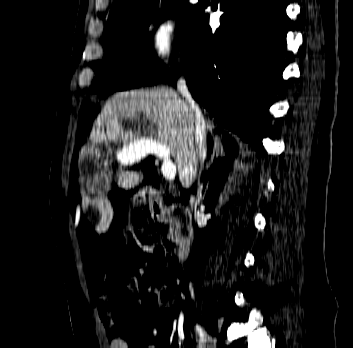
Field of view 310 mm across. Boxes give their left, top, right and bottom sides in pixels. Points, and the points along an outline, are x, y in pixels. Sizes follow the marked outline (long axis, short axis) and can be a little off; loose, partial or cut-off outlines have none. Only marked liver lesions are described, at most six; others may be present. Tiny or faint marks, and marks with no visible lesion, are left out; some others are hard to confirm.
Liver CT, sagittal reformatted image, liver window.
{"findings": "There are three marked areas on this plane; they are parts of two liver lesions. (1a) Hypoattenuating part in the left liver lobe, subcapsular, at (99, 169). (1b) 3.3 x 2.2 cm hypoattenuating part in the liver, outline (136, 111) (143, 111) (144, 114) (147, 114) (147, 116) (150, 117) (151, 120) (153, 120) (153, 122) (156, 125) (156, 130) (153, 136) (138, 136) (138, 134) (134, 133) (133, 130) (124, 130) (120, 120) (124, 120) (125, 117) (133, 117). (2) Ovoid hypoattenuating lesion, 1.8 x 1.1 cm, in the left liver lobe, subcapsular, outline (89, 205) (95, 205) (95, 207) (97, 208) (99, 219) (96, 222) (96, 224) (92, 224) (92, 222) (88, 219) (87, 211).", "appearance": "Part 1a is hypoattenuating to the liver parenchyma by about 50 HU (70 versus 120 HU).", "impression": "Multiple liver lesions. All are hypoattenuating to the liver."}